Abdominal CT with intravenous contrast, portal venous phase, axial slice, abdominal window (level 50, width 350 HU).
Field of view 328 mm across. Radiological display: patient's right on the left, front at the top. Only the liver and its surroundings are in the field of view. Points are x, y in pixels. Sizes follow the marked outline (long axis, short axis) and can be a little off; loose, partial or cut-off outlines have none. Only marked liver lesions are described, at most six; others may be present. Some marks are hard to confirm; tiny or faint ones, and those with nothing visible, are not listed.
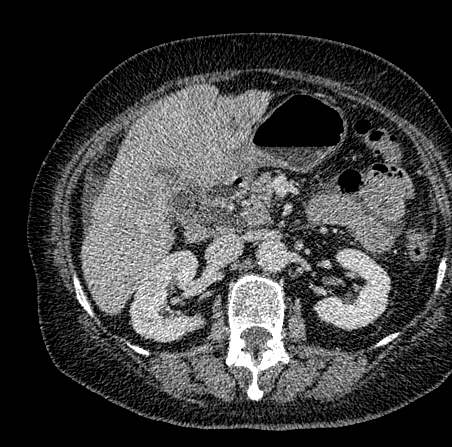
At least two marked liver lesions are seen on this slice. (1) Hypoattenuating lesion, in the liver, at (172, 183). (2) Hypoattenuating, poorly enhancing focal lesion in the left lobe, at (232, 123). It is larger on the slices above.